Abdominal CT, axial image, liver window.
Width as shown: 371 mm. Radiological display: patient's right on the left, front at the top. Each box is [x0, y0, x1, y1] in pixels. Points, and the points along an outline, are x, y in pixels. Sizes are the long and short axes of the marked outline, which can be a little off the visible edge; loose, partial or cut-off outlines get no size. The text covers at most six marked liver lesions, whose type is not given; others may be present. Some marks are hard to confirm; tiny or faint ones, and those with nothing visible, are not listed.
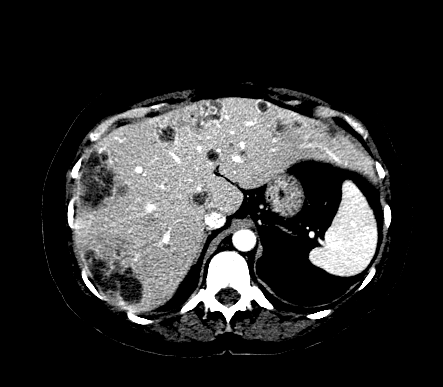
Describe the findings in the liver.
This slice shows ten marked areas, which belong to seven liver lesions. (1) Hypoattenuating mass lesion, 61 x 38 mm, in the right lobe, within [84, 246, 141, 302]. (2) Hypoattenuating mass lesion, 50 x 42 mm, in the right liver lobe, within [78, 151, 127, 209]. (3) Hypoattenuating lesion in the left liver lobe, at (211, 108). (4a) Round hypoattenuating part in the liver, at (167, 134). This slice passes near its upper end. (5) 14 x 11 mm ovoid hypoattenuating lesion in the liver, within [192, 192, 207, 205]. (4b) Hypoattenuating part, in the left liver lobe, at (279, 126). This slice passes near its upper end.
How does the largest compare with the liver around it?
Lesion 1's attenuation is about 30 HU; the adjacent liver is about 95 HU. Its attenuation is heterogeneous, from about 5 to 90 HU.